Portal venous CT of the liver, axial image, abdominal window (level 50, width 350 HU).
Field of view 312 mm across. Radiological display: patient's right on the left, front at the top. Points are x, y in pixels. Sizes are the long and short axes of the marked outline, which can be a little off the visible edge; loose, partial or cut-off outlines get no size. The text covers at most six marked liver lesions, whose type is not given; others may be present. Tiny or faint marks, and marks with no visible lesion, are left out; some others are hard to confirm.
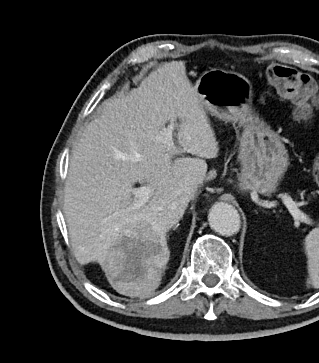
A hypoattenuating mass lesion is seen in the right liver lobe, abutting the liver capsule; it measures about 74 by 61 mm on this slice. It is hypoattenuating to the liver parenchyma by about 35 HU (75 versus 110 HU).